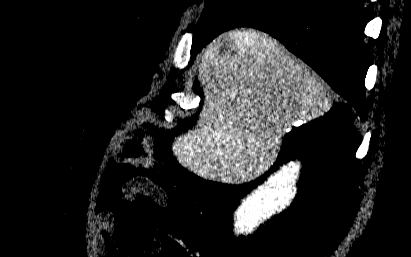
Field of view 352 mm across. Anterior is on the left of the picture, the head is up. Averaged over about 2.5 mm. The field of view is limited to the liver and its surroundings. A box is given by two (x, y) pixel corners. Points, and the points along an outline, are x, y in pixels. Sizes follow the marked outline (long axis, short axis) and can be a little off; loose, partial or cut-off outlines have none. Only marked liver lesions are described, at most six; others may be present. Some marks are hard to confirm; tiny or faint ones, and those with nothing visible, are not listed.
CT of the upper abdomen, portal venous phase, sagittal reformat, narrow liver window (level 80, width 150 HU).
Findings: There is a round hypoattenuating focal lesion in the right liver lobe, measuring about 20 by 17 mm. Its attenuation is about 70 HU; the adjacent liver is about 100 HU. Its outline runs through (223, 36) (226, 36) (233, 41) (237, 50) (236, 54) (231, 56) (221, 56) (218, 54) (217, 42) (220, 37).
Impression: Round hypoattenuating focal lesion in the right liver lobe, 2.0 cm on this plane.